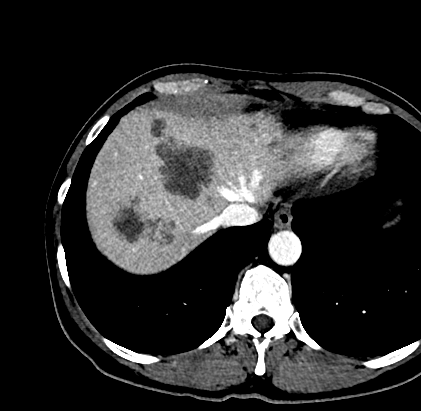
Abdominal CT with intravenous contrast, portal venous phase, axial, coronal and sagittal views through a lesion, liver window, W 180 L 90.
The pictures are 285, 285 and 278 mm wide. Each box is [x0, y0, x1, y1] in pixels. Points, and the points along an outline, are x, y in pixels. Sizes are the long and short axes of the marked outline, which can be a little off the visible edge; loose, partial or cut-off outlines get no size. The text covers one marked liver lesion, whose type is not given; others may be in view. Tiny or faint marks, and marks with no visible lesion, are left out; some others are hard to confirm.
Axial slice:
Rounded hypoattenuating, poorly enhancing lesion in the liver, about 4.5 x 3.9 cm. It is hypoattenuating to the liver parenchyma by about 60 HU (55 versus 115 HU). Its outline runs through 167,140 173,140 179,144 206,149 211,153 211,180 196,198 188,198 174,194 165,188 160,171 163,161 155,149 159,143.
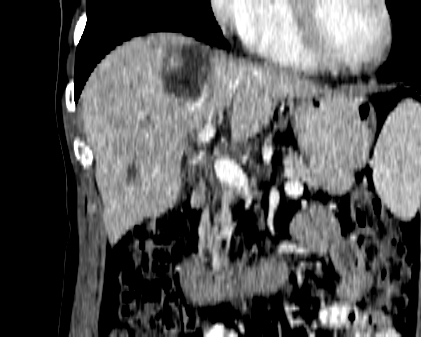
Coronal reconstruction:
4.5 x 3.6 cm. Its edge follows 168,40 193,40 194,44 204,44 204,48 208,49 210,53 212,74 210,75 209,83 206,84 206,88 201,89 200,97 196,97 195,101 183,101 182,97 169,97 169,93 165,92 160,67.
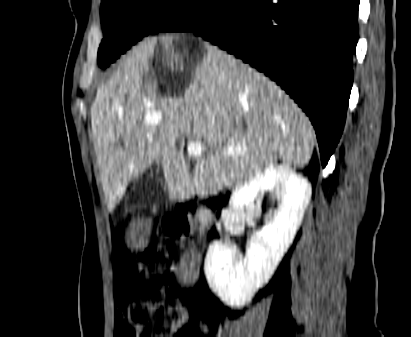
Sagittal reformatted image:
4.9 x 3.9 cm. Its outline runs through 174,36 193,36 194,40 201,40 205,49 204,57 196,67 192,83 189,84 189,88 184,89 182,97 157,97 155,89 150,88 149,83 142,83 142,71 152,57 157,40 173,40.
Conclusion: The lesion has a longest axial diameter of 45 mm over all slices, spans 45 mm from top to bottom and holds about 34 mL.